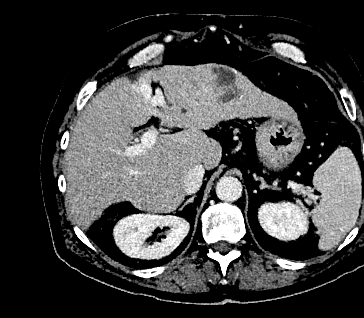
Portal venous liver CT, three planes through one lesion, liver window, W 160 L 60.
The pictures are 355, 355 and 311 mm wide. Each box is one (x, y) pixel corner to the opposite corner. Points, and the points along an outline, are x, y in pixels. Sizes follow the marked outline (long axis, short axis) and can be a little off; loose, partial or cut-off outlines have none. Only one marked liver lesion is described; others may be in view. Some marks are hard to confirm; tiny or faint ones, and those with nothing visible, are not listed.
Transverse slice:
Hypoattenuating, poorly enhancing lesion in the left liver lobe, about 3.8 x 2.3 cm. Its attenuation is about 40 HU; the adjacent liver is about 80 HU. Position: (212, 66) to (240, 102).
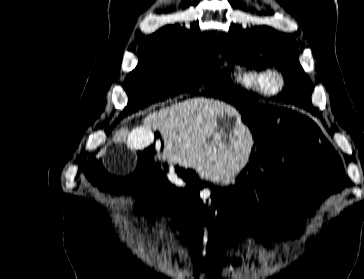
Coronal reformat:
3.7 x 2.4 cm. It lies within (206, 113) to (235, 146).
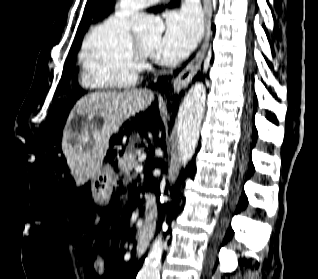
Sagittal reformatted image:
4.2 x 3.9 cm. Its bounding box is (66, 113) to (103, 153).
IMPRESSION: The lesion spans 36 mm transverse, 39 mm anteroposterior and 40 mm craniocaudal, volume about 18 mL.